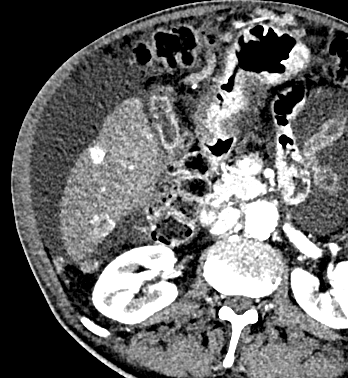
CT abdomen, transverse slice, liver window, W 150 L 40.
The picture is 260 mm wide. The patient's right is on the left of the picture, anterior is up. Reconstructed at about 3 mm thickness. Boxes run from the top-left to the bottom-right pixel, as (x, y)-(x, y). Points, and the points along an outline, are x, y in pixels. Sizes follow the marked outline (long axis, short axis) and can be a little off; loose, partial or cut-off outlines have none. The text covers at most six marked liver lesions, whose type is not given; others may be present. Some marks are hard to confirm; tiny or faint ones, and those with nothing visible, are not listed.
Findings: Two marked liver lesions are seen on this slice. (1) Faintly hyperattenuating lesion, 15 x 14 mm, in the right hepatic lobe, outline (96, 218) (107, 218) (108, 221) (111, 223) (111, 229) (102, 234) (96, 233) (93, 229) (93, 221). (2) Round hyperattenuating focal lesion, 12 x 10 mm, in the right liver lobe, outline (95, 148) (102, 149) (103, 157) (101, 161) (96, 162) (92, 160) (92, 151). Lesion 1 is hyperattenuating to the liver parenchyma by about 10 HU (60 versus 50 HU).
Conclusion: Two liver lesions in the right lobe, the largest 1.5 cm on this slice.